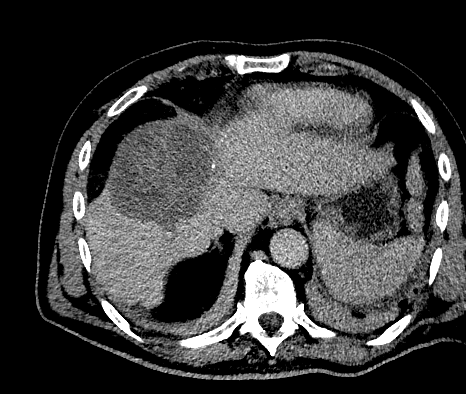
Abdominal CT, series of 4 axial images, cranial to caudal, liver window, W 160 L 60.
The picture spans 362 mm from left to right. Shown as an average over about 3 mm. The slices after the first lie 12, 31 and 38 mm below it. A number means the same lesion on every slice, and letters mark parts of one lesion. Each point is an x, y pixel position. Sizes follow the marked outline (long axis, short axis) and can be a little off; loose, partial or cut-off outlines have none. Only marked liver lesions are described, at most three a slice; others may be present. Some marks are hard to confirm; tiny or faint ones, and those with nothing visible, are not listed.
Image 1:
(1) This slice shows a round hypoattenuating lesion mainly in the right lobe, about 94 x 80 mm. It measures about 40 HU against about 70 HU in the liver around it.
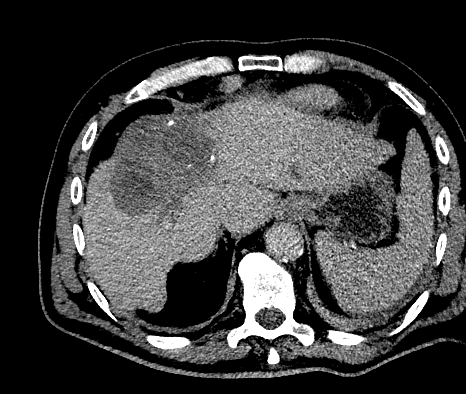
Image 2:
Two focal liver lesions are marked on this slice. (1) Hypoattenuating mass lesion, 97 x 70 mm, mostly in the right hepatic lobe, at (162, 159). (2) 11 x 7 mm oval hypoattenuating focal lesion in the left hepatic lobe, at (294, 170). Lesion 1 measures about 45 HU against about 70 HU in the liver around it.
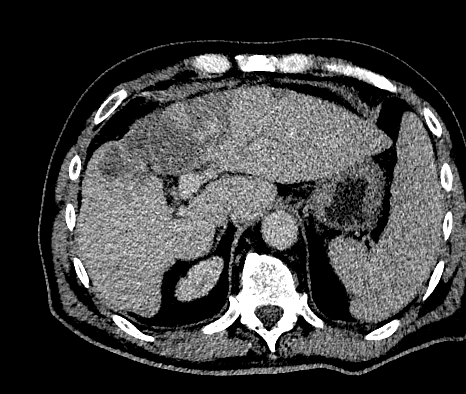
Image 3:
This slice shows two marked liver lesions. (1) Large lobulated faintly hypoattenuating mass in the liver, at (170, 148). (3) 10 x 8 mm round hypoattenuating lesion in the left lobe, subcapsular, at (277, 94). Lesion 1 measures about 50 HU against about 65 HU in the liver around it. Its outline is notched, as when neighboring lesions touch.
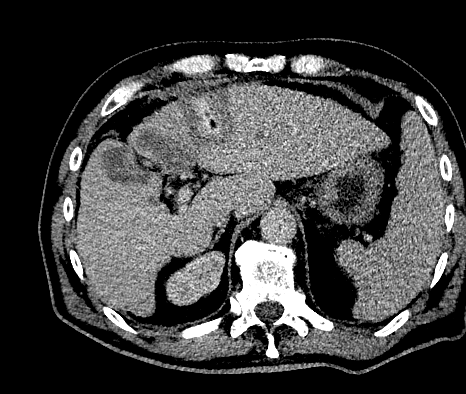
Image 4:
This slice shows four marked areas, which belong to two liver lesions. (1a) 47 x 44 mm rounded nearly isoattenuating part in the liver, at (206, 115). (1b) 45 x 28 mm hypoattenuating part in the right hepatic lobe, at (116, 162). (1c) 47 x 22 mm hypoattenuating part mostly in the right hepatic lobe, at (172, 156). Part 1a's attenuation is about 60 HU; the adjacent liver is about 65 HU.
IMPRESSION: Four marked liver lesions are seen on these slices in both lobes.